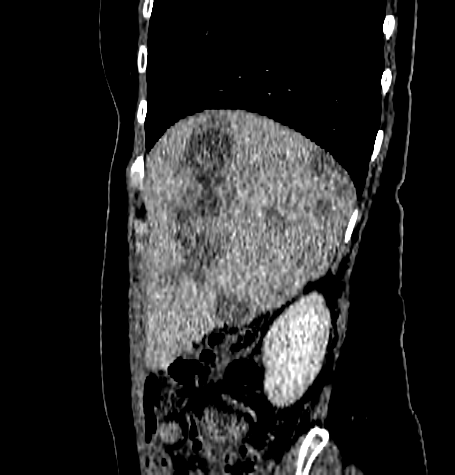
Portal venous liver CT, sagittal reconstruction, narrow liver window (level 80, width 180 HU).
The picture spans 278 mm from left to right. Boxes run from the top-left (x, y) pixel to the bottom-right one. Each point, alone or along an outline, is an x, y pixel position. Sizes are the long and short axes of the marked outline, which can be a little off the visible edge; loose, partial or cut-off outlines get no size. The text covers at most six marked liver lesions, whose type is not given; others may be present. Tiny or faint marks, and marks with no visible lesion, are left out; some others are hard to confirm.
Findings: There are at least four marked areas on this plane; they are parts of at least three liver lesions. (1a) Large hypoattenuating part in the right hepatic lobe, at (205, 164). (1b) Hypoattenuating, poorly enhancing part, 24 x 19 mm, in the right hepatic lobe, within (212, 295) to (250, 324). (2) Oval hypoattenuating, poorly enhancing lesion, 14 x 11 mm, in the right lobe, within (310, 151) to (326, 173). (3) 10 x 9 mm round poorly enhancing, hypoattenuating lesion in the right lobe, within (317, 200) to (330, 215). Part 1a is hypoattenuating to the liver parenchyma by about 35 HU (55 versus 90 HU). It is partially enhancing, ranging from about 25 to 85 HU. It may consist of adjoining lesions.
IMPRESSION: Multiple liver lesions in the right lobe. All are hypoattenuating to the liver.